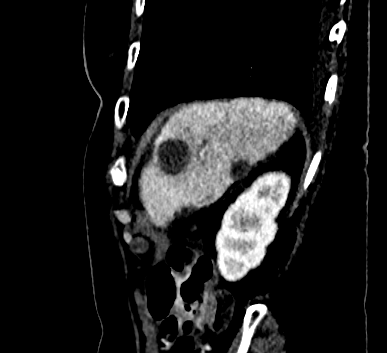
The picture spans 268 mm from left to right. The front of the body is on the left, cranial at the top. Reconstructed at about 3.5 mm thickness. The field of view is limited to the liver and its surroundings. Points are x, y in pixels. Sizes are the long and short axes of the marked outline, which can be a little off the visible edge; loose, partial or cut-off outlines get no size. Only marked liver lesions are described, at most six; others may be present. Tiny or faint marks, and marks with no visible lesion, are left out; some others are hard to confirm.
CT of the upper abdomen, portal venous phase, sagittal reconstruction, liver window.
Two marked liver lesions are seen on this plane. (1) 27 x 23 mm rounded hypoattenuating lesion in the right liver lobe, at (173, 154). (2) Round hypoattenuating, poorly enhancing lesion, 16 x 14 mm, in the right liver lobe, toward the back, subcapsular, at (240, 169). Lesion 1 is hypoattenuating to the liver parenchyma by about 70 HU (35 versus 105 HU). It is well defined.